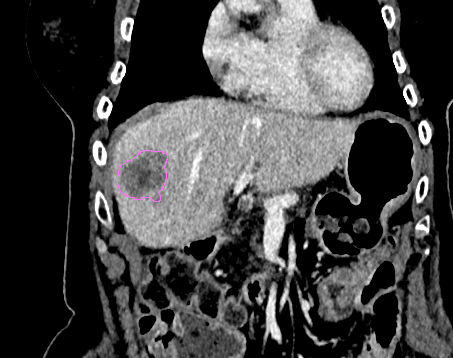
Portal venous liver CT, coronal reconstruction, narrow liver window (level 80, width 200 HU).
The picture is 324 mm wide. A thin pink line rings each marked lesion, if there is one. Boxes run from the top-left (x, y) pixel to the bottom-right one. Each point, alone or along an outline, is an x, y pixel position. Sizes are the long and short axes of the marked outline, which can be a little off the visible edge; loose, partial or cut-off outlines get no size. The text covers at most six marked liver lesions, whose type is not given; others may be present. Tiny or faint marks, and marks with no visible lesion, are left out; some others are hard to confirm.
On this image: A hypoattenuating lesion is seen in the right liver lobe; it measures about 42 x 36 mm on this plane. It measures about 65 HU against about 110 HU in the liver around it.
Conclusion: Hypoattenuating lesion in the right liver lobe, up to 4.2 cm here.